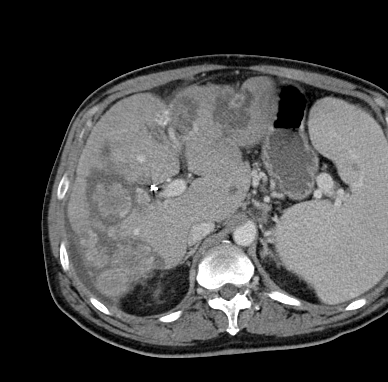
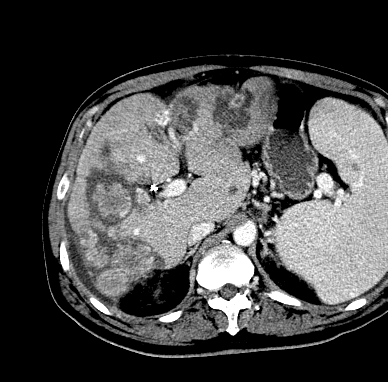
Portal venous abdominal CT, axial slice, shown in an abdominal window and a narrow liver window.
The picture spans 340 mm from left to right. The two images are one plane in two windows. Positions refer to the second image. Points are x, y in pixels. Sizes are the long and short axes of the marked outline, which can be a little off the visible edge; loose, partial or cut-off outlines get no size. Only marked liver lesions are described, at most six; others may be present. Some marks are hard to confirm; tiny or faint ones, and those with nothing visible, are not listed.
Findings: This slice shows six marked areas, which belong to three liver lesions. (1a) Slightly hypoattenuating part, 79 by 54 mm, in the right liver lobe, at (110, 264). (1b) Large hypoattenuating, poorly enhancing part, in the right hepatic lobe, at (110, 197). (1c) Hypoattenuating, poorly enhancing part, 52 by 36 mm, in the left liver lobe, at (231, 111). (1d) 31 by 26 mm poorly enhancing, hypoattenuating part mainly in the left lobe, at (183, 110). (2) Hypoattenuating, poorly enhancing focal lesion in the liver, at (156, 133). (3) 8 mm hypoattenuating lesion in the liver, at (232, 190). Lesion 3 is too small to characterize. Part 1a's attenuation is about 65 HU; the adjacent liver is about 80 HU. It is partially enhancing, ranging from about 25 to 90 HU.
IMPRESSION: Multiple liver lesions in both lobes. All are hypoattenuating to the liver.